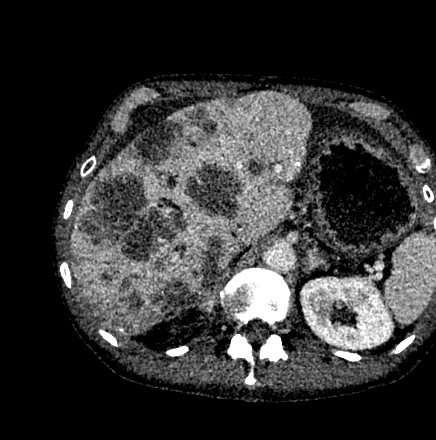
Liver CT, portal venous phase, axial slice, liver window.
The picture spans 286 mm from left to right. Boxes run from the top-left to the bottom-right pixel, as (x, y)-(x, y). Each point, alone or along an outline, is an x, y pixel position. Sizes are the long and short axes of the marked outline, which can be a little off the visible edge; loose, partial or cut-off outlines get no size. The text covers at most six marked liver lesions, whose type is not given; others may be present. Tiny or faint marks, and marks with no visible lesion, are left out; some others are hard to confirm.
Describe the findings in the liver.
There are at least six marked areas on this slice; they are parts of at least three liver lesions. (1a) Large hypoattenuating part mainly in the right lobe, at (121, 214). (1b) Large hypoattenuating part mostly in the right hepatic lobe, at (170, 296). (1c) Poorly enhancing, hypoattenuating part, 39 by 32 mm, in the liver, within (187, 164)-(242, 218). (2) 10 by 10 mm round poorly enhancing, hypoattenuating focal lesion in the left hepatic lobe, within (248, 160)-(262, 174). (1d) Hypoattenuating part, in the left liver lobe, at (234, 98). (3) Hypoattenuating focal lesion in the right liver lobe, toward the back, at (107, 277). This slice passes near its lower end.
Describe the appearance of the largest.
Part 1a measures about 55 HU against about 115 HU in the liver around it. It enhances only in part, measuring from about 30 to 100 HU. It could be a cluster of lesions or two adjacent lesions that have merged.